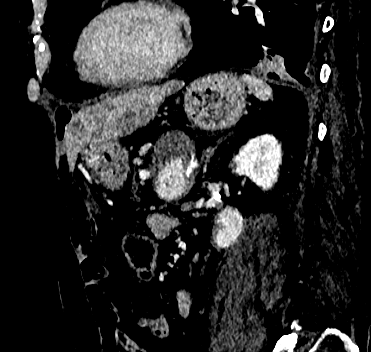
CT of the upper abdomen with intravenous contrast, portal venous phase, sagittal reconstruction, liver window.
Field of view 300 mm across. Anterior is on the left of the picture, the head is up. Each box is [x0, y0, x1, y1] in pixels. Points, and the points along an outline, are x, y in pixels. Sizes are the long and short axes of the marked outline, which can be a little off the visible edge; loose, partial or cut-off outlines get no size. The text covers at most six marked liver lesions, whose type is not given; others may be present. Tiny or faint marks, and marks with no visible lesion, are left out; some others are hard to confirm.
{"findings": "This plane shows at least two marked liver lesions. (1) Lobulated hypoattenuating mass lesion in the left hepatic lobe, subcapsular, at (127, 120). Only its margin lies in this plane. (2) Rounded poorly enhancing, hypoattenuating focal lesion, 12 by 10 mm, in the left hepatic lobe, subcapsular, within [68, 120, 81, 131].", "appearance": "Lesion 1's attenuation is about 65 HU; the adjacent liver is about 85 HU. It could be a cluster of lesions or two adjacent lesions that have merged.", "impression": "Multiple liver lesions in the left lobe."}